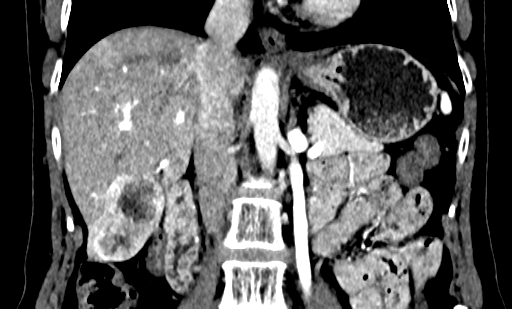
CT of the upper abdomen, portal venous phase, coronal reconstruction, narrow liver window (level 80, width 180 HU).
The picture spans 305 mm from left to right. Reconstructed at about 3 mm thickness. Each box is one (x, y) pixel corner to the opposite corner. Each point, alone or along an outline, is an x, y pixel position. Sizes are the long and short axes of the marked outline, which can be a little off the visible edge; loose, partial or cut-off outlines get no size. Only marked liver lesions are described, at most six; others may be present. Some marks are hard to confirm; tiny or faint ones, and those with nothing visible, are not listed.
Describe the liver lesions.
There is a mass with heterogeneous contrast enhancement in the right lobe.
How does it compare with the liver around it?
It is partially enhancing, ranging from about 30 to 140 HU.
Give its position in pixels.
Position: (135, 204).